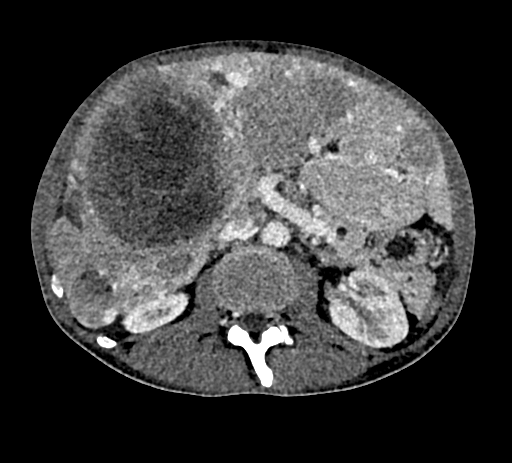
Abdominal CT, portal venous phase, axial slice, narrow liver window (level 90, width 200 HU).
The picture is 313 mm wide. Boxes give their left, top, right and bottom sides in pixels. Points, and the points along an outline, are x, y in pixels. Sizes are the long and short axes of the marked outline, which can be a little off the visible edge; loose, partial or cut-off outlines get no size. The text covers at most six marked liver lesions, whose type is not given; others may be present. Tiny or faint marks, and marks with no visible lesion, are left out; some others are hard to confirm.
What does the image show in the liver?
There are at least four marked areas on this slice; they are parts of at least three liver lesions. (1a) Ovoid hypoattenuating part, 122 x 89 mm, in the liver, within left=85, top=78, right=231, bottom=275. (1b) 75 x 56 mm hypoattenuating part in the left lobe, within left=236, top=73, right=358, bottom=165. (2) Hypoattenuating lesion in the right hepatic lobe, at (97, 291). (3) 28 x 19 mm ovoid hypoattenuating focal lesion in the left liver lobe, within left=401, top=126, right=433, bottom=170.
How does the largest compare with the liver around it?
Part 1a is hypoattenuating to the liver parenchyma by about 45 HU (50 versus 95 HU). It enhances only in part, measuring from about 25 to 80 HU.